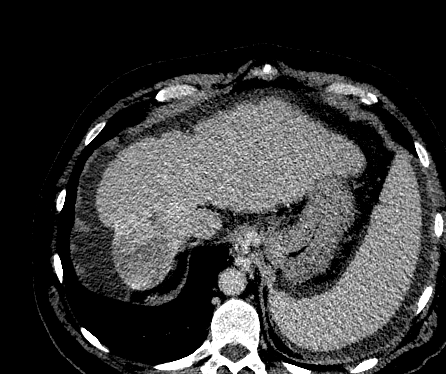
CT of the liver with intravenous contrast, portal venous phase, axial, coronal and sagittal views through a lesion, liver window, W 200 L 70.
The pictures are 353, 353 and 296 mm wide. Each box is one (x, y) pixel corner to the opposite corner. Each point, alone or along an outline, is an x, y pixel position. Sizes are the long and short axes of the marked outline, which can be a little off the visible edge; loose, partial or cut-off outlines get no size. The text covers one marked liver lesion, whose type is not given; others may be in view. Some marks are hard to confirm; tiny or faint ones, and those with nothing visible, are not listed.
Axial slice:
Hypoattenuating lesion mostly in the right hepatic lobe. Its attenuation is about 65 HU; the adjacent liver is about 90 HU. It lies at (142, 256).
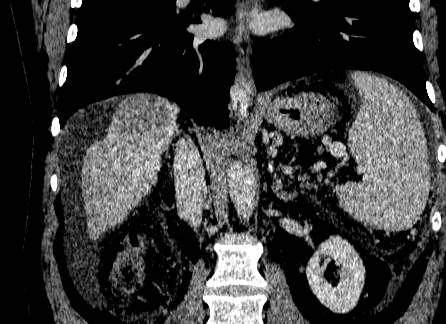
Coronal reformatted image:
48 x 38 mm. Outline: 128,97 158,97 159,101 166,101 166,109 169,115 169,120 166,127 156,137 151,139 138,139 131,136 126,136 122,133 118,133 112,128 112,120 115,111 122,104 122,101 128,100.
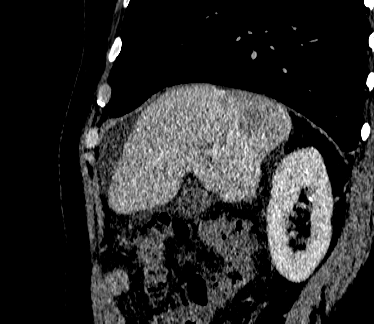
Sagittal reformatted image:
Position: (254, 118).
Conclusion: Hypoattenuating lesion mostly in the right hepatic lobe.